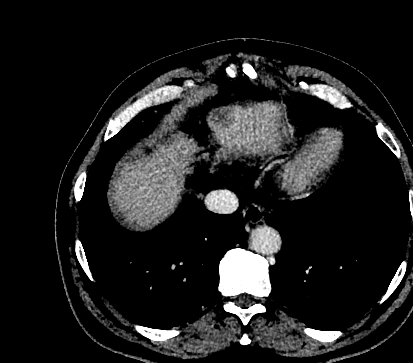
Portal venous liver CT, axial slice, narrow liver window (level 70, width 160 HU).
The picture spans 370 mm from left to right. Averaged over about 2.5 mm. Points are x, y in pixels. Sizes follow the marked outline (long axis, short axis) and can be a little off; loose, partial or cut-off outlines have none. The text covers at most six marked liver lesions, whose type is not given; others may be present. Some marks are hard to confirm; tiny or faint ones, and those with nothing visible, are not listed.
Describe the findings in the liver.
There is a poorly enhancing, hypoattenuating focal lesion in the liver. It is larger on the slices below.
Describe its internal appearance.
Its attenuation is about 50 HU; the adjacent liver is about 80 HU.
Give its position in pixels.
Position: (223, 117).